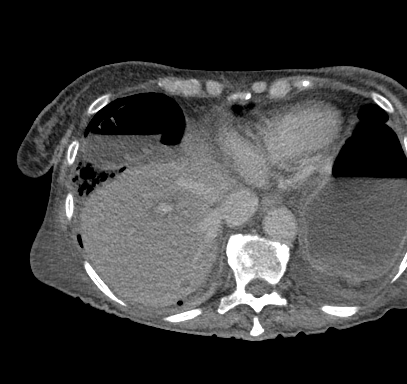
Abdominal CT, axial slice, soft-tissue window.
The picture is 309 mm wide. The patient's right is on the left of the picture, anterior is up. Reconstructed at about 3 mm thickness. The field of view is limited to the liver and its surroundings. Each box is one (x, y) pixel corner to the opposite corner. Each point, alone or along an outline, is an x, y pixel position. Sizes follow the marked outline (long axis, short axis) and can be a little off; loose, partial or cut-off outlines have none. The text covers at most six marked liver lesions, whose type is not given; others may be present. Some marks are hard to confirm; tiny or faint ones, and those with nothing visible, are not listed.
Description: There is a hypoattenuating focal lesion in the right lobe, measuring about 6 mm. It is too small to characterize. Position: (182, 281) to (189, 287).
Impression: Hypoattenuating focal lesion, 6 mm, in the right lobe.